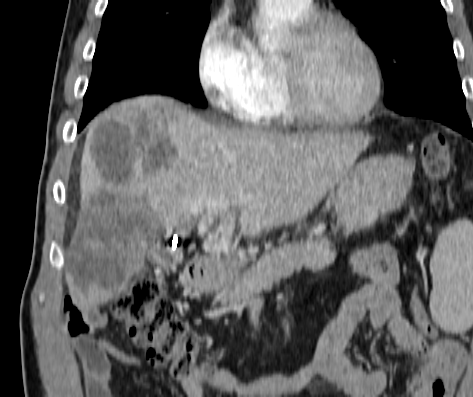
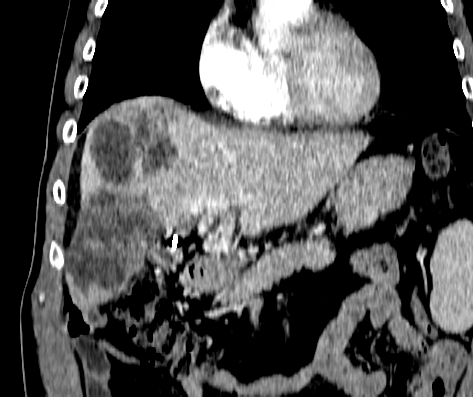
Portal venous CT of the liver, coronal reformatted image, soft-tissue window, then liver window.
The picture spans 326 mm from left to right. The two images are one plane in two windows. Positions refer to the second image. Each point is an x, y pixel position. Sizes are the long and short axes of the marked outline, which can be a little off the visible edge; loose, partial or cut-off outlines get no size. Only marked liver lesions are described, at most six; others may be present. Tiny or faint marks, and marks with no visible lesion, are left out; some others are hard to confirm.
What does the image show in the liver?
This plane shows a hypoattenuating, poorly enhancing mass lesion in the right lobe, about 128 x 58 mm overall.
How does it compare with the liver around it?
It measures about 35 HU against about 85 HU in the liver around it. Its outline is notched, as when neighboring lesions touch.